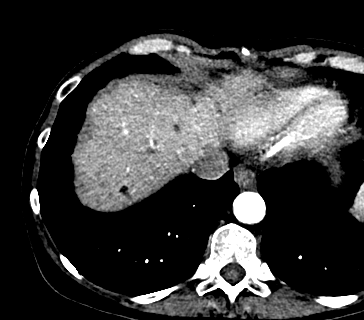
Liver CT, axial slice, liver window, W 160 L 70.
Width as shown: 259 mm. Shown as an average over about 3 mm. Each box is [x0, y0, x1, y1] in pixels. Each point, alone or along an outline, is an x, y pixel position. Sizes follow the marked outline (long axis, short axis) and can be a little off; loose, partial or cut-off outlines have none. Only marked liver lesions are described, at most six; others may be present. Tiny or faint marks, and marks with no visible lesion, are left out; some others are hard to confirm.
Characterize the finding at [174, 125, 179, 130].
Hypoattenuating lesion in the liver, about 0.5 cm. It is too small to characterize.
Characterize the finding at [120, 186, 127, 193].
Hypoattenuating lesion in the right hepatic lobe, about 0.6 cm. It is too small to characterize.